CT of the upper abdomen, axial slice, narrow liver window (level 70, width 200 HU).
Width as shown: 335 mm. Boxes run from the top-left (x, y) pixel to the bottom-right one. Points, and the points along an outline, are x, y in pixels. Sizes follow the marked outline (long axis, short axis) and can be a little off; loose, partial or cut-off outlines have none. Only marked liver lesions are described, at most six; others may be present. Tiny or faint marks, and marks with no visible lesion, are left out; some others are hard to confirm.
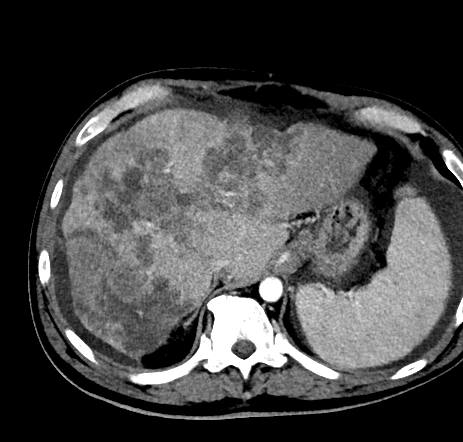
{"findings": "This slice shows at least two marked areas that join into one lesion outside it. (1a) Hypoattenuating part in the liver, 160 by 77 mm overall, within (94, 122) to (302, 248). (1b) Hypoattenuating part in the right liver lobe, 103 by 68 mm overall, within (69, 228) to (191, 352).", "appearance": "Part 1a measures about 60 HU against about 85 HU in the liver around it. It may consist of adjoining lesions."}